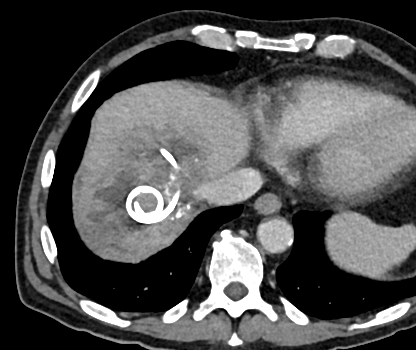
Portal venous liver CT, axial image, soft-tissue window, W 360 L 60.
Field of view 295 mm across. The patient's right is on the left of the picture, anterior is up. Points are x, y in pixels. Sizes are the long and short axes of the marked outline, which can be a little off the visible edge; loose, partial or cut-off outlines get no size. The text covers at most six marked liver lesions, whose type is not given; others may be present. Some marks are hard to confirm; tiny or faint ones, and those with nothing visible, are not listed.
This slice shows a large hypoattenuating mass mostly in the right hepatic lobe. It is hypoattenuating to the liver parenchyma by about 40 HU (60 versus 100 HU). It is heterogeneous, ranging from about 15 to 125 HU. It may consist of adjoining lesions. It contains markedly hyperattenuating material (over 1000 HU). It lies at (152, 158).